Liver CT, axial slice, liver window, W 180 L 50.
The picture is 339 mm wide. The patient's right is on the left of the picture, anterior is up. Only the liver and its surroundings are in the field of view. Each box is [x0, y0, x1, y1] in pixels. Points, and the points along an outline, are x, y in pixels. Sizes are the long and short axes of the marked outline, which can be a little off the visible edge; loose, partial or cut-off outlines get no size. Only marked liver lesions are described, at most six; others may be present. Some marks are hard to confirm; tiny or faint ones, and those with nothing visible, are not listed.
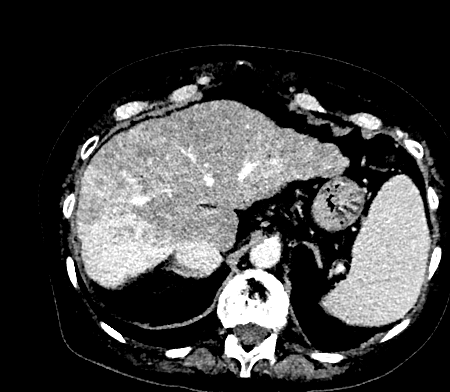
- Findings: This slice shows at least two marked liver lesions. (1) Hypoattenuating mass mostly in the right hepatic lobe, at (168, 218). (2) Slightly hypoattenuating focal lesion, in the right lobe, at (93, 213).
- Appearance: Lesion 1 measures about 75 HU against about 95 HU in the liver around it.
- Impression: Multiple liver lesions in the right lobe.